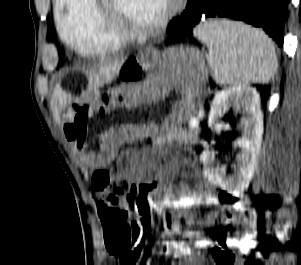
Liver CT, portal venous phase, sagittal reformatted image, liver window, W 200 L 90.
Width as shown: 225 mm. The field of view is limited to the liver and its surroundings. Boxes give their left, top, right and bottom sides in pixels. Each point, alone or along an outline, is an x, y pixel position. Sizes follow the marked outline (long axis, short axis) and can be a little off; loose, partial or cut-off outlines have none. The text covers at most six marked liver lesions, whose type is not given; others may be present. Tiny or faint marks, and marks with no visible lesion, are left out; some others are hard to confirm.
- Findings: This plane shows a hypoattenuating lesion in the left hepatic lobe, about 22 x 20 mm.
- Appearance: It is hypoattenuating to the liver parenchyma by about 80 HU (15 versus 95 HU). Its margin is well defined.
- Position: (72, 70) (81, 70) (81, 73) (85, 74) (85, 76) (87, 77) (88, 86) (87, 89) (83, 89) (81, 91) (82, 96) (69, 96) (67, 90) (62, 89) (62, 87) (60, 86) (59, 81) (61, 77) (64, 77) (65, 74) (71, 74).
- Impression: Hypoattenuating lesion, 2.2 cm, in the left hepatic lobe.